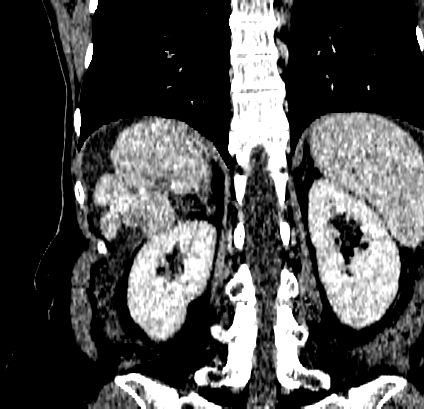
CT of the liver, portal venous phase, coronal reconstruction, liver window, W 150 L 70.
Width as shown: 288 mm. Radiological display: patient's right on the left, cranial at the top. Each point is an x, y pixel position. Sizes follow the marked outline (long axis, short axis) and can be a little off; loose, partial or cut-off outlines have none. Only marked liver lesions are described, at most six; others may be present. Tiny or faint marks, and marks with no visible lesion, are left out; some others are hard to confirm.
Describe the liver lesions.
This plane shows a hypoattenuating, poorly enhancing focal lesion in the right hepatic lobe.
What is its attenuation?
Its attenuation is about 55 HU; the adjacent liver is about 90 HU.
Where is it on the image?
Position: (161, 185).